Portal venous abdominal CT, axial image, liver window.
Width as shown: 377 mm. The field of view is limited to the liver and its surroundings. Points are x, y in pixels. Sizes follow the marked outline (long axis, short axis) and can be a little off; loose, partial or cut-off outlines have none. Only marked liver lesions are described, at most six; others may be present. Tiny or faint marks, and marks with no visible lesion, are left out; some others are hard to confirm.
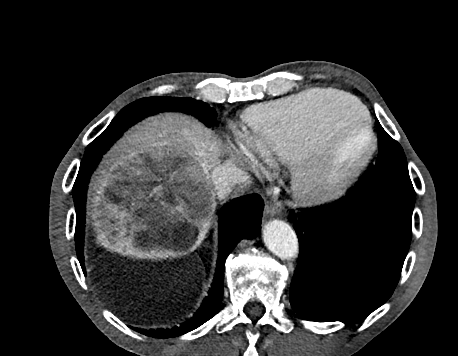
Description: A rounded hypoattenuating lesion is seen mainly in the right lobe; it measures about 103 x 90 mm on this slice. It is hypoattenuating to the liver parenchyma by about 30 HU (55 versus 85 HU). It enhances only in part, measuring from about 20 to 90 HU.
Impression: Rounded hypoattenuating lesion mainly in the right lobe, 10.3 cm on this slice.